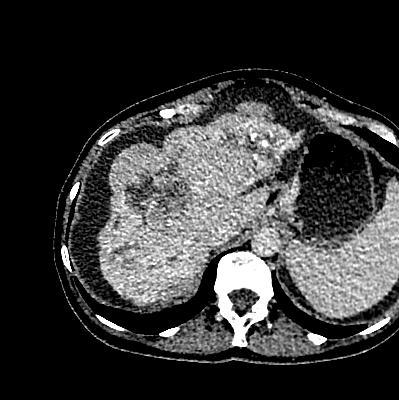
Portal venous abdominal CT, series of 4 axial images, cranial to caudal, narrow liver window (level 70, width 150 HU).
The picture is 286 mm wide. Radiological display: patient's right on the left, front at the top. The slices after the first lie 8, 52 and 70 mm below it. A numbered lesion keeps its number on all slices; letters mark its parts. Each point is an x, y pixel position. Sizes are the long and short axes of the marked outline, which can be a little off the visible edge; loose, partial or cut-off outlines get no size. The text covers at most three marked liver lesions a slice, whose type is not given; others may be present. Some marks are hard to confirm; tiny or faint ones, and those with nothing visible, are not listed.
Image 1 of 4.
Four marked liver lesions are seen on this slice. (1) Hypoattenuating mass mainly in the right lobe, at (153, 187). (2) Hypoattenuating lesion in the left hepatic lobe, at (232, 140). (3) Hypoattenuating lesion, in the right hepatic lobe, at (122, 250). It is larger on the slices above. Lesion 1 is hypoattenuating to the liver parenchyma by about 25 HU (70 versus 95 HU). It is partially enhancing, ranging from about 30 to 100 HU.
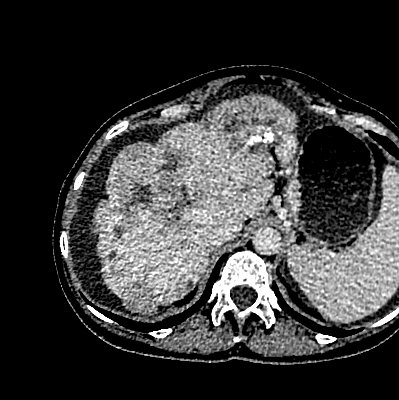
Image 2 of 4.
At least two marked liver lesions are seen on this slice. (1) Large slightly hypoattenuating mass lesion mostly in the right hepatic lobe, at (164, 193). (2) Hypoattenuating lesion in the left hepatic lobe, at (232, 127). Lesion 1 measures about 75 HU against about 90 HU in the liver around it. It enhances only in part, measuring from about 35 to 100 HU.
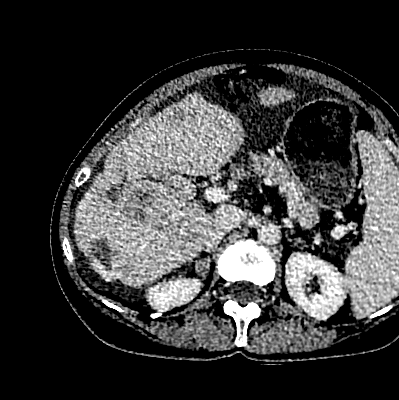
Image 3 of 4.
Two marked liver lesions are seen on this slice. (1) Hypoattenuating lesion, in the right hepatic lobe, at (138, 204). This slice passes near its lower end. (4) Ovoid hypoattenuating, poorly enhancing lesion, 2.3 x 1.4 cm, in the right lobe, at (100, 250). Lesion 1 is hypoattenuating to the liver parenchyma by about 20 HU (70 versus 90 HU). It enhances only in part, measuring from about 35 to 95 HU.
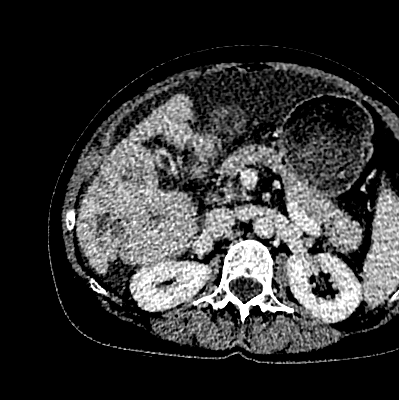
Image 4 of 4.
(5) Poorly enhancing, hypoattenuating lesion in the right lobe. It measures about 50 HU against about 90 HU in the liver around it. Location on the image: (103, 222).
Conclusion: These slices show six marked liver lesions in both lobes.